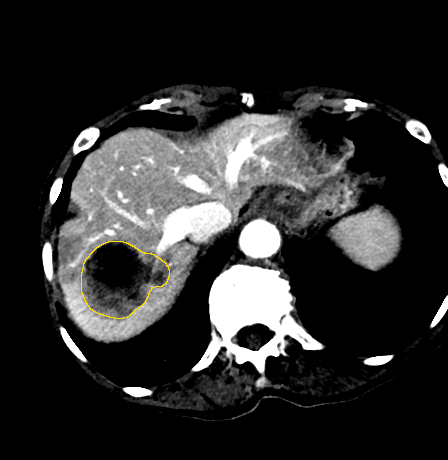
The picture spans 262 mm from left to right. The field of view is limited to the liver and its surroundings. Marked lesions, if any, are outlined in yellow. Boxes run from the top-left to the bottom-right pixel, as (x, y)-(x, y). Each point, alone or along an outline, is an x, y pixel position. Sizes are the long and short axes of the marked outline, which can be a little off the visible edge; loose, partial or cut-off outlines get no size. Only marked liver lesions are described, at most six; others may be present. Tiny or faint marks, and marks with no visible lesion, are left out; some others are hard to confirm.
Abdominal CT, transverse slice, liver window, W 150 L 110.
A round hypoattenuating lesion is seen in the right lobe; it measures about 5.2 x 4.5 cm on this slice. It is hypoattenuating to the liver parenchyma by about 80 HU (50 versus 130 HU). It is heterogeneous.